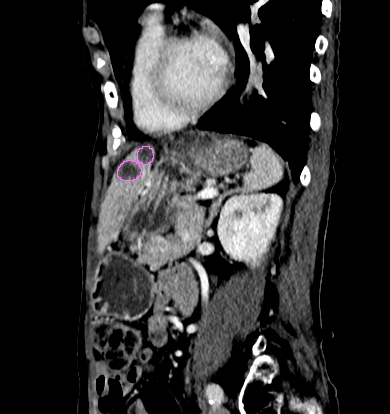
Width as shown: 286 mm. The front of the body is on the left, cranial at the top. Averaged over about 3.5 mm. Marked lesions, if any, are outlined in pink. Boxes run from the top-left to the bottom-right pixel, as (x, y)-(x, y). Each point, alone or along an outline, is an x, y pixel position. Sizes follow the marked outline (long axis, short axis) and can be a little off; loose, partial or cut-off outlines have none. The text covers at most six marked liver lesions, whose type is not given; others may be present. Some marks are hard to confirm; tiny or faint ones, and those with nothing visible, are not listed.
CT of the upper abdomen with intravenous contrast, portal venous phase, sagittal reformat, narrow liver window (level 80, width 160 HU).
This plane shows two marked areas that join into one lesion outside it. (1a) 1.7 x 1.4 cm poorly enhancing, hypoattenuating part in the left liver lobe, at (129, 170). (1b) 1.3 x 1.1 cm round part in the left lobe, at (145, 155). Part 1a is hypoattenuating to the liver parenchyma by about 55 HU (45 versus 100 HU).